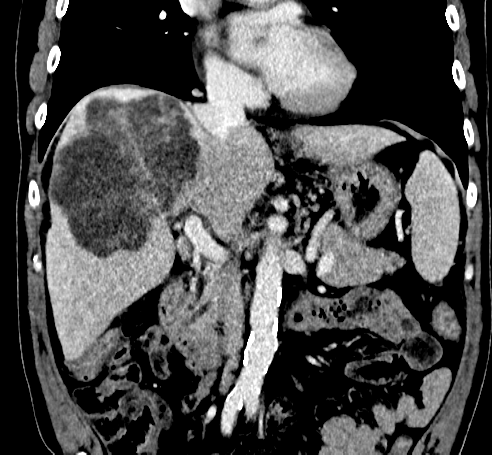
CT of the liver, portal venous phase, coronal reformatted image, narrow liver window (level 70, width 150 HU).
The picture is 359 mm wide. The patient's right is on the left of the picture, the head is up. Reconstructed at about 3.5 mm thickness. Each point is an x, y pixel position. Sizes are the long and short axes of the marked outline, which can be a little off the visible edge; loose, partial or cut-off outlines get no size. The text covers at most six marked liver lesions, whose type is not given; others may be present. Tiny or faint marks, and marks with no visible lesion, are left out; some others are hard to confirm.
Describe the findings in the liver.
There is a large hypoattenuating mass in the right lobe.
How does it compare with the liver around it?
It is hypoattenuating to the liver parenchyma by about 55 HU (40 versus 95 HU). It is well defined.
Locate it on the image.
It lies at (133, 163).